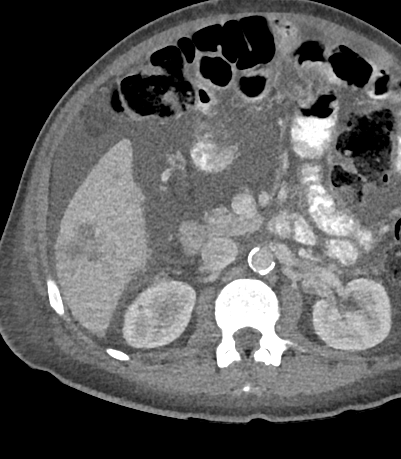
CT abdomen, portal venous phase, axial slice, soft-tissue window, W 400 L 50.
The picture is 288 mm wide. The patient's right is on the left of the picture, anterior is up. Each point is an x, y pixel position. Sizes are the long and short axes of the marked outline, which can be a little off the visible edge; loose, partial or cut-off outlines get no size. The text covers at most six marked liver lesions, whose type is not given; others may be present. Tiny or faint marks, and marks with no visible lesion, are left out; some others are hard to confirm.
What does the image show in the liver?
A hypoattenuating lesion is seen in the right lobe. This slice passes near its upper end.
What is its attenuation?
It is hypoattenuating to the liver parenchyma by about 40 HU (60 versus 100 HU).
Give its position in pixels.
Position: (84, 245).